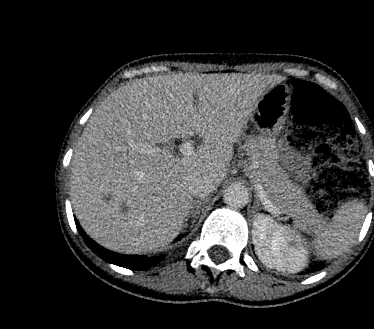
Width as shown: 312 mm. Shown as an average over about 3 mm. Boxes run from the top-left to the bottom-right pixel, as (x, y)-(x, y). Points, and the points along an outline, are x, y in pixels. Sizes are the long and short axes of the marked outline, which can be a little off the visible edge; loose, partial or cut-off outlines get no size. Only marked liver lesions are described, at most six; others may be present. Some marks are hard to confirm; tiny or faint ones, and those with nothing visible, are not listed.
CT of the upper abdomen, axial image, narrow liver window (level 80, width 200 HU).
This slice shows a hypoattenuating lesion in the right liver lobe, toward the back. It lies at (124, 208).